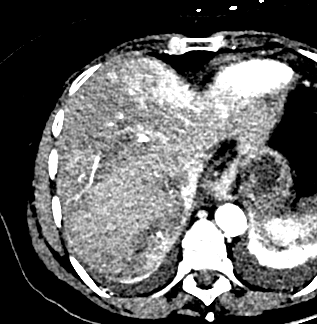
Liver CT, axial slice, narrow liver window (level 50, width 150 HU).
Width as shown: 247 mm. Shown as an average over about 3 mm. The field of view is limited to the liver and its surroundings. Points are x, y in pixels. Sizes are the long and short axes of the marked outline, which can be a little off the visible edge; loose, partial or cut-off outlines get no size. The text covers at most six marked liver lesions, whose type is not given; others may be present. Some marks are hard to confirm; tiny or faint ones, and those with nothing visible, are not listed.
Findings: Large almost isoattenuating mass mostly in the right hepatic lobe. Its attenuation is about 70 HU; the adjacent liver is about 65 HU. Location on the image: (127, 196).
Summary: Large almost isoattenuating mass mostly in the right hepatic lobe on this slice.